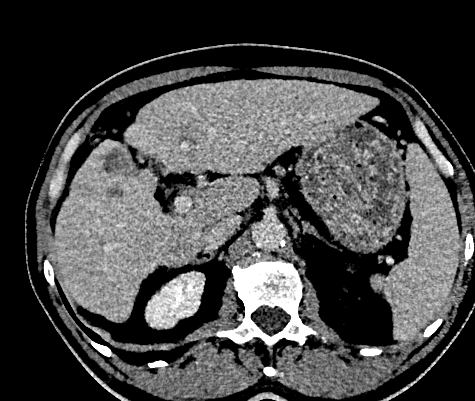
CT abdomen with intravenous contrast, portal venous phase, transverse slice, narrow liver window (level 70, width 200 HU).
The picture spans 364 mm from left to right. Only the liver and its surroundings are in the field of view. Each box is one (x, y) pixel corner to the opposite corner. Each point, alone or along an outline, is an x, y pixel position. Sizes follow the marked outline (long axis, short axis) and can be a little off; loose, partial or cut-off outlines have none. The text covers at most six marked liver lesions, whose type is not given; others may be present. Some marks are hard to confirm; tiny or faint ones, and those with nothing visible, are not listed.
Description: One marked liver lesion appears as two separate parts on this slice. (1a) Hypoattenuating, poorly enhancing part, in the right liver lobe, at (116, 160). This slice passes near its lower end. (1b) Oval poorly enhancing, hypoattenuating part, in the right hepatic lobe, at (115, 192). It is larger on the slices above. Part 1a is hypoattenuating to the liver parenchyma by about 35 HU (55 versus 90 HU).